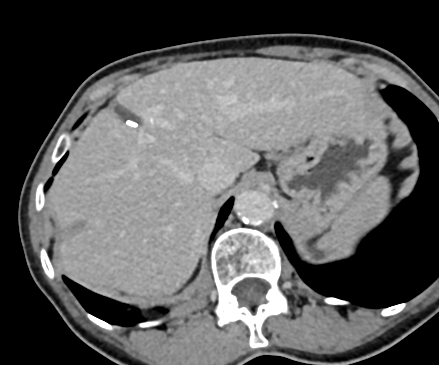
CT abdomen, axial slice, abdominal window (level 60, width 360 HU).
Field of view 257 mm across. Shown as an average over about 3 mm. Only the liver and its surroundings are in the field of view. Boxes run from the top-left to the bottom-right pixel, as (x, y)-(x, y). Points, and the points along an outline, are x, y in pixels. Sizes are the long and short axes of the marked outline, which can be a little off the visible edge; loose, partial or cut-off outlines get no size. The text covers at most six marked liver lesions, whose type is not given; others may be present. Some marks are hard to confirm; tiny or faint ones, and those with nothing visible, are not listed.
- Findings: Hypoattenuating lesion in the right hepatic lobe. This slice passes near its upper end.
- Position: (78, 226).
- Impression: Hypoattenuating lesion in the right hepatic lobe on this slice.